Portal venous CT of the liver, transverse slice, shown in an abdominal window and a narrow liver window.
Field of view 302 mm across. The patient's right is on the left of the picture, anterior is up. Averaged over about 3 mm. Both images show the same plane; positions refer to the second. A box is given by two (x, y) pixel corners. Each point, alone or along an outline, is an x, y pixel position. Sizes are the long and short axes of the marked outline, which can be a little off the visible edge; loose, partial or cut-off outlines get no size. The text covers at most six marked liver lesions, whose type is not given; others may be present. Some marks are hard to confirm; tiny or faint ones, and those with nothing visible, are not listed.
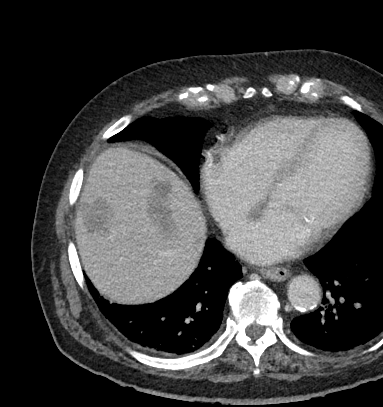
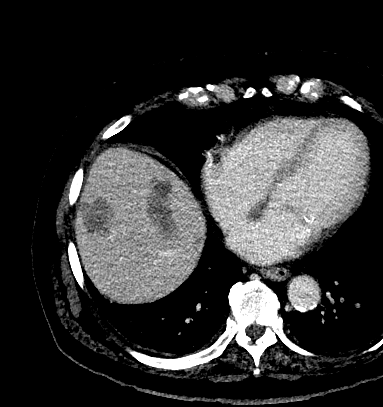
FINDINGS: This slice shows two marked areas that join into one lesion outside it. (1a) Hypoattenuating, poorly enhancing part, mostly in the right hepatic lobe, at (158, 205). (1b) 3.2 x 2.7 cm hypoattenuating, poorly enhancing part in the right liver lobe, within (79, 197)-(113, 236). Part 1a measures about 60 HU against about 95 HU in the liver around it.